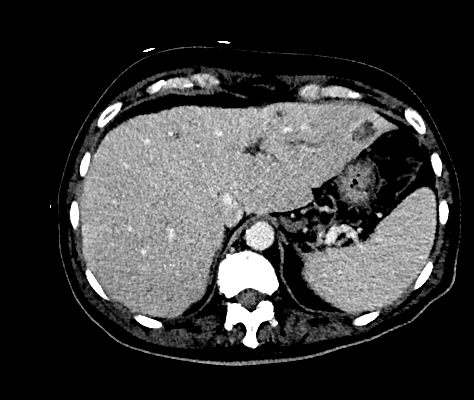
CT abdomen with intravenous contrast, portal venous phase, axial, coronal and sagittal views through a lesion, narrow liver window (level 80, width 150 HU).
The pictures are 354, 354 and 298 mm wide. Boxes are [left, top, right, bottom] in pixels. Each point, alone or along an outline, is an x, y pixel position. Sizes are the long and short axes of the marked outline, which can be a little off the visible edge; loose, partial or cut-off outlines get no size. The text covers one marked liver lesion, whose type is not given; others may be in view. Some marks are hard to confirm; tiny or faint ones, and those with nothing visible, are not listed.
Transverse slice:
There is a poorly enhancing, hypoattenuating lesion in the left lobe, measuring about 19 by 16 mm. Its attenuation is about 60 HU; the adjacent liver is about 95 HU. Its edge follows 365,121 370,121 372,123 376,129 376,133 370,141 366,143 361,143 354,140 352,136 353,131.
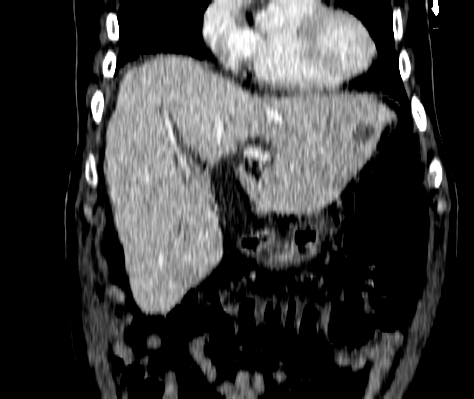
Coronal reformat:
19 by 17 mm. Its outline runs through 360,121 367,121 368,124 372,124 372,126 375,127 375,133 372,137 372,140 367,140 366,143 356,143 356,141 353,140 352,134 354,127 356,127 357,124 360,123.
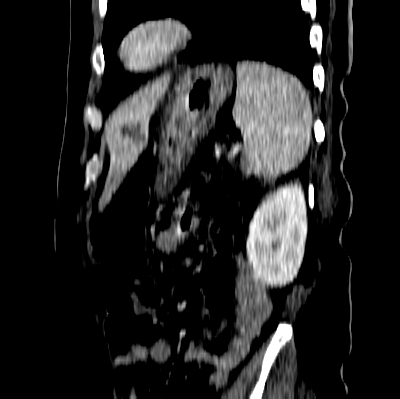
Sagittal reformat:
18 by 17 mm. Its outline runs through 130,121 138,121 138,123 141,124 141,126 143,127 142,140 139,140 138,143 133,143 132,140 125,140 125,137 122,136 121,127 123,127 124,124 129,124.
Conclusion: The lesion spans 19 mm transverse, 17 mm anteroposterior and 18 mm craniocaudal, volume about 2.5 mL.